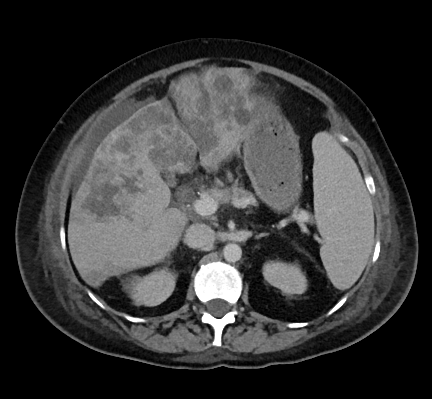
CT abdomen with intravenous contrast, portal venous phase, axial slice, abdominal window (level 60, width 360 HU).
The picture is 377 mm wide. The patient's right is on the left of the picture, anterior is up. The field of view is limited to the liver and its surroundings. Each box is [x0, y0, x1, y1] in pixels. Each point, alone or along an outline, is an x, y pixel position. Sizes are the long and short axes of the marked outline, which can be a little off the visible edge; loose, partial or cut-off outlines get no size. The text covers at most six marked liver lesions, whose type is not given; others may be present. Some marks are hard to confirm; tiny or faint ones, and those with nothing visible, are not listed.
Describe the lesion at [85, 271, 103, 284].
Oval hypoattenuating lesion in the right lobe, toward the back, about 1.7 x 1.3 cm. Its attenuation is about 45 HU; the adjacent liver is about 70 HU.
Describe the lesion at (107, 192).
Large poorly enhancing, hypoattenuating lesion in the liver. Its attenuation is about 45 HU; the adjacent liver is about 75 HU. Its outline is notched, as when neighboring lesions touch.